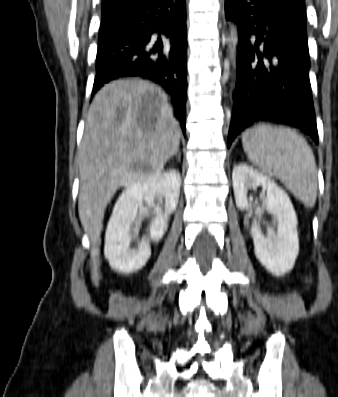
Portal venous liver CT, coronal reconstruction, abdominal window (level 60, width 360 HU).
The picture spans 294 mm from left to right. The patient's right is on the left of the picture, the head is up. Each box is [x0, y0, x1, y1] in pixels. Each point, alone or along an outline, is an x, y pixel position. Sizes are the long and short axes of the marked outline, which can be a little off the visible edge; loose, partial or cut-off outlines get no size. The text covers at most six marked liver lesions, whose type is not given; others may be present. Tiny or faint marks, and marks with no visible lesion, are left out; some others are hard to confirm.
- Findings: This plane shows at least three marked areas, which belong to at least two liver lesions. (1a) Oval hypoattenuating, poorly enhancing part, 3.8 x 2.4 cm, mainly in the right lobe, outline 147,90 156,90 156,92 160,93 160,96 162,97 160,116 155,130 140,130 140,128 137,127 134,116 134,110 135,107 137,106 138,100 142,96 142,93 146,93. (1b) Hypoattenuating part in the right hepatic lobe, at (139, 170). (2) Oval hypoattenuating, poorly enhancing lesion, 1.9 x 1.2 cm, in the right hepatic lobe, outline 118,104 125,104 125,106 127,107 125,120 123,120 122,123 114,123 114,121 112,120 114,110 116,109.
- Appearance: Part 1a measures about 45 HU against about 85 HU in the liver around it.
- Impression: Multiple liver lesions in the right lobe. All are hypoattenuating to the liver.